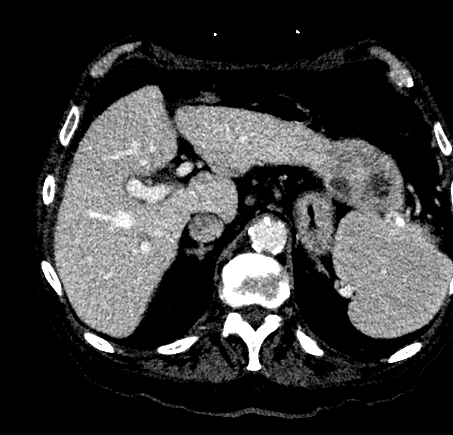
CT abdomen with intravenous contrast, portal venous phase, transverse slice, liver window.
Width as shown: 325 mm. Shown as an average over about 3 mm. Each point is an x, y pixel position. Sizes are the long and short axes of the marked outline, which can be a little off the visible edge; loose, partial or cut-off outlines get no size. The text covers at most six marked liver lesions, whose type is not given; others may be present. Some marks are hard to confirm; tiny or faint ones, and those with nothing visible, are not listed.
- Findings: This slice shows a hypoattenuating lesion in the left liver lobe, abutting the liver capsule, about 63 x 46 mm.
- Appearance: Its attenuation is about 100 HU; the adjacent liver is about 125 HU. It shows heterogeneous contrast enhancement, from about 50 to 120 HU.
- Impression: Hypoattenuating lesion in the left liver lobe, up to 6.3 cm here.